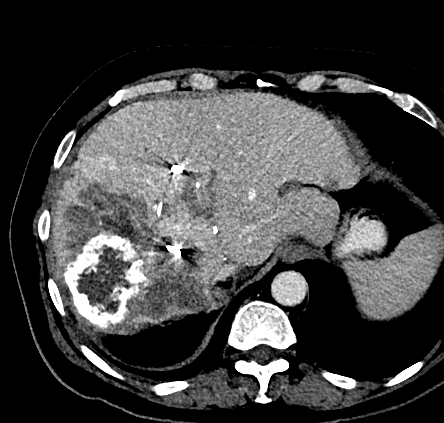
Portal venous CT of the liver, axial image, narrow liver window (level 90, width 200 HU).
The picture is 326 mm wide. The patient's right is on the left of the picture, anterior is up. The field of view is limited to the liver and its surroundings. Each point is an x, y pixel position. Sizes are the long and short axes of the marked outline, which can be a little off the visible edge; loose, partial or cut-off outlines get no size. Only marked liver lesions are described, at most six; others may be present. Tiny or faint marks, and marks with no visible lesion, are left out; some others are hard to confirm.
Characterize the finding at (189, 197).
Hypoattenuating focal lesion in the liver. It is larger on the slices above. Its attenuation is about 75 HU; the adjacent liver is about 110 HU.
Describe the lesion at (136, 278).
Large heterogeneous lesion mainly in the right lobe, subcapsular. A markedly hyperattenuating focus of over 1000 HU lies within it.
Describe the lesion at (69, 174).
Hypoattenuating lesion in the right liver lobe. It is larger on the slices below.